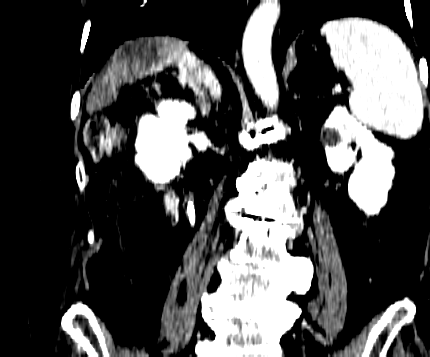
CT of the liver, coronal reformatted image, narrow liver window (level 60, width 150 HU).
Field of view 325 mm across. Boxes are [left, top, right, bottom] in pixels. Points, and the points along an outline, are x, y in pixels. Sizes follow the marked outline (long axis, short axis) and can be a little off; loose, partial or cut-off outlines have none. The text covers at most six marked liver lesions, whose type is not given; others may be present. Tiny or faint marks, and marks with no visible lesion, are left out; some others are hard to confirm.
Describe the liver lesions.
There is a hypoattenuating focal lesion in the right liver lobe, subcapsular.
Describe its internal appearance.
Its attenuation is about 25 HU; the adjacent liver is about 60 HU.
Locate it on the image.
It lies at (143, 54).